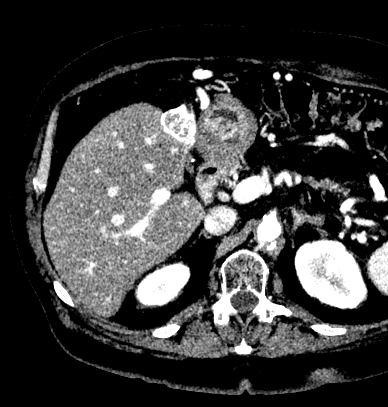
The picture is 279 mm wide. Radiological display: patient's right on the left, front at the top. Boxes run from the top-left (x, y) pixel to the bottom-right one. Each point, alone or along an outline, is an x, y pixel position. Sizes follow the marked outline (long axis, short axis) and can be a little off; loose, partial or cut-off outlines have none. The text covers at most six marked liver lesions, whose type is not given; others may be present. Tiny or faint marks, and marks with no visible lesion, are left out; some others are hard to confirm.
CT abdomen, transverse slice, narrow liver window (level 60, width 200 HU).
Description: This slice shows a hyperattenuating lesion in the liver, subcapsular, about 2.5 x 2.0 cm. Its attenuation is about 140 HU; the adjacent liver is about 75 HU. It is heterogeneous. A markedly hyperattenuating focus of over 300 HU lies within it at (182, 110). Outline: 176,107 185,109 192,119 191,135 188,138 177,137 163,124 164,115 169,110.
Impression: Hyperattenuating lesion, 2.5 cm, in the liver.